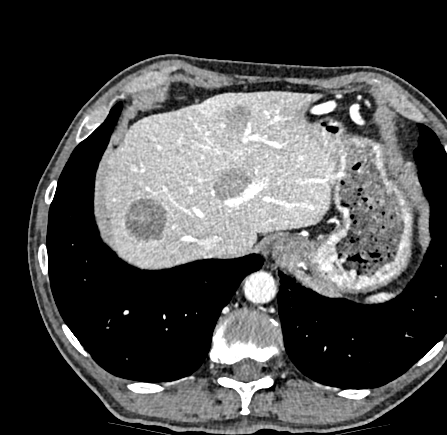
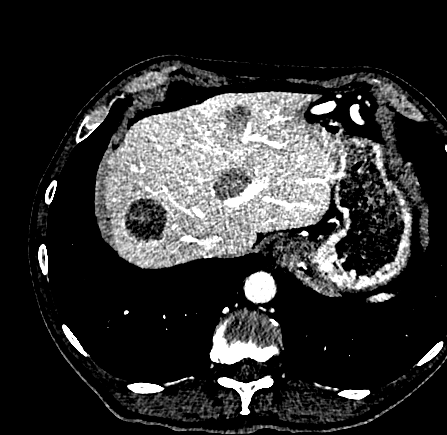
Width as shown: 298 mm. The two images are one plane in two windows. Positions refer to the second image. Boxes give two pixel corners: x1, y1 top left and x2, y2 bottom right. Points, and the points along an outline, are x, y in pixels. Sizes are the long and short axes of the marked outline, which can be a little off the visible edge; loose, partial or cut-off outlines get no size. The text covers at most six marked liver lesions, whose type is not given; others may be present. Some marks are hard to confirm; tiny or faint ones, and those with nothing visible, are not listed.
CT abdomen, axial slice, soft-tissue window, then liver window.
Description: Three marked liver lesions are seen on this slice. (1) 29 by 28 mm round hypoattenuating lesion mostly in the right hepatic lobe, within x1=126 y1=200 x2=165 y2=239. (2) 25 by 19 mm hypoattenuating lesion in the left liver lobe, within x1=214 y1=169 x2=250 y2=199. (3) Rounded hypoattenuating lesion, 20 by 17 mm, in the left lobe, within x1=225 y1=102 x2=249 y2=129. Lesion 1's attenuation is about 55 HU; the adjacent liver is about 140 HU. Its attenuation is heterogeneous, from about 20 to 90 HU. It is well defined.
Impression: Multiple liver lesions in both lobes, up to 2.9 cm here. All are hypoattenuating to the liver.